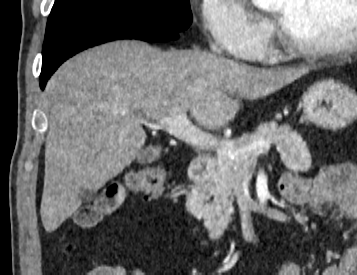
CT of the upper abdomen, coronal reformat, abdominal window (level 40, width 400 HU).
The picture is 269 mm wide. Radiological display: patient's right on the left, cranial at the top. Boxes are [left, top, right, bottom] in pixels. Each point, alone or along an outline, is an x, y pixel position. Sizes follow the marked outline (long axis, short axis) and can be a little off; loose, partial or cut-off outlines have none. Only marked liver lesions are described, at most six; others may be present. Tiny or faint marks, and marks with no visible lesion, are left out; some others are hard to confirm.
Findings: This plane shows a hypoattenuating focal lesion in the right lobe. It is hypoattenuating to the liver parenchyma by about 75 HU (-5 versus 70 HU). It is well defined. Location on the image: (84, 194).
Conclusion: Hypoattenuating focal lesion in the right lobe on this plane.